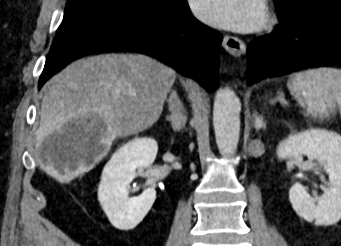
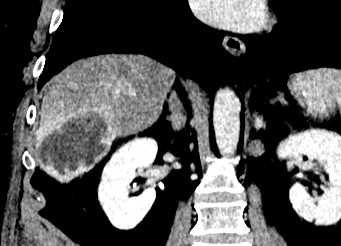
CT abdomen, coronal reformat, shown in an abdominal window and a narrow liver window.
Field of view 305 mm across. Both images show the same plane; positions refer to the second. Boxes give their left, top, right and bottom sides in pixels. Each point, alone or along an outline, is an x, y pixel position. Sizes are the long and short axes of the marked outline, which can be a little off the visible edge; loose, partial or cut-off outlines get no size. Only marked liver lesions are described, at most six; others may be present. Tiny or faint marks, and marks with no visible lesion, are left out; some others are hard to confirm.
Findings: Hypoattenuating mass lesion in the right liver lobe, about 6.8 x 4.5 cm. Its attenuation is about 25 HU; the adjacent liver is about 75 HU. Its edge follows (90, 113) (94, 113) (102, 117) (106, 125) (106, 134) (104, 139) (105, 149) (93, 163) (89, 166) (80, 167) (74, 171) (60, 173) (51, 164) (42, 162) (39, 157) (39, 148) (47, 136) (52, 132) (59, 130) (61, 126) (71, 118).
Summary: Hypoattenuating mass lesion, 6.8 cm, in the right liver lobe.